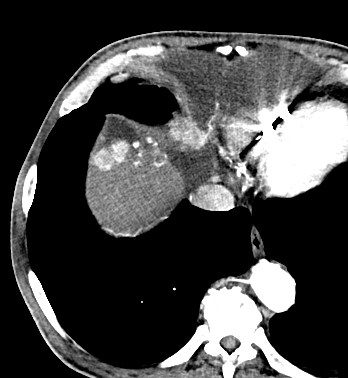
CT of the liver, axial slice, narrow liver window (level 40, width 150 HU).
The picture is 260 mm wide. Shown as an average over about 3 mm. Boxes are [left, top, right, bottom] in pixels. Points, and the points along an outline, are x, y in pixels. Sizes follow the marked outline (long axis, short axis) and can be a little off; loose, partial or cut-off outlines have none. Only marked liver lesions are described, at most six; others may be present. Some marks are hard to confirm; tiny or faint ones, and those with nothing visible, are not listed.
- Findings: This slice shows three marked areas that join into one lesion outside it. (1a) Lobulated hyperattenuating part, mainly in the right lobe, at (103, 160). This slice passes near its upper end. (1b) Hyperattenuating part, in the left lobe, at (190, 136). It is larger on the slices below. (1c) Rounded slightly hyperattenuating part in the liver, at (158, 158). This slice passes near its upper end.
- Appearance: Part 1a measures about 85 HU against about 40 HU in the liver around it. It may consist of adjoining lesions.